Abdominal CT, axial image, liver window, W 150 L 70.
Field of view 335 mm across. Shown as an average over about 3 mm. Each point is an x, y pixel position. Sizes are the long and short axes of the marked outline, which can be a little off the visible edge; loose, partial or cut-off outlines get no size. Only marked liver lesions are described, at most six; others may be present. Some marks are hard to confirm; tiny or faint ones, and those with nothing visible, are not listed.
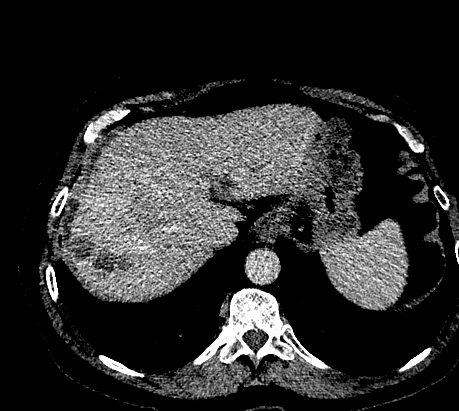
Description: Lobulated hypoattenuating mass lesion in the right lobe, about 48 x 17 mm overall. It is hypoattenuating to the liver parenchyma by about 35 HU (45 versus 80 HU). Its outline is notched, as when neighboring lesions touch.
Conclusion: Lobulated hypoattenuating mass lesion, 4.8 cm, in the right lobe.